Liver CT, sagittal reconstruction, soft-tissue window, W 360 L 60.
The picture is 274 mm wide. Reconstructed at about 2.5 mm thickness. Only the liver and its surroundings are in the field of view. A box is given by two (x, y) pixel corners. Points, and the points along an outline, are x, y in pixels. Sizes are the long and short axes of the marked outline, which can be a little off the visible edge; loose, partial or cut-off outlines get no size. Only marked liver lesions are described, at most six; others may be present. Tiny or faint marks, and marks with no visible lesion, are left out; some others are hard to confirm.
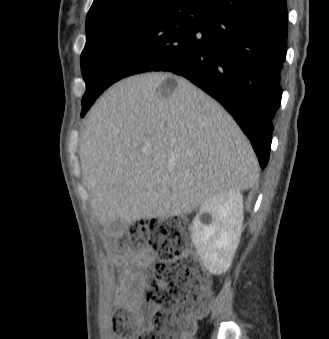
{"findings": "Ovoid hypoattenuating focal lesion in the right hepatic lobe, about 20 by 14 mm.", "appearance": "Its attenuation is about 35 HU; the adjacent liver is about 90 HU. It is well defined.", "position": "It lies within (158, 77)-(177, 97).", "impression": "Ovoid hypoattenuating focal lesion in the right hepatic lobe, up to 2.0 cm here."}